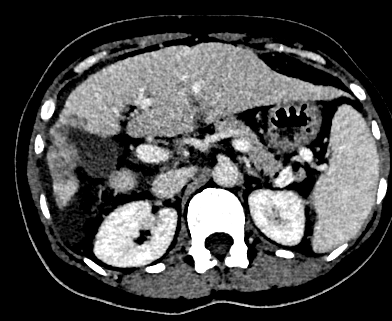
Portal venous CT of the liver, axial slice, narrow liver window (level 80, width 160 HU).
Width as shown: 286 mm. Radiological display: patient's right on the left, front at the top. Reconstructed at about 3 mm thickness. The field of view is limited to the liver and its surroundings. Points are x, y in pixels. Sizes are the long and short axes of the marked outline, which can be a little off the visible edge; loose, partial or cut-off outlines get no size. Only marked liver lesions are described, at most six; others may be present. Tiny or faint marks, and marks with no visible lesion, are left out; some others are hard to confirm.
Findings: Two focal liver lesions are marked on this slice. (1) Hypoattenuating mass lesion, in the right liver lobe, at (58, 167). This slice passes near its lower end. (2) Hypoattenuating, poorly enhancing focal lesion in the liver, at (194, 102). It is larger on the slices below. Lesion 1 measures about 75 HU against about 100 HU in the liver around it.
Impression: Multiple liver lesions.